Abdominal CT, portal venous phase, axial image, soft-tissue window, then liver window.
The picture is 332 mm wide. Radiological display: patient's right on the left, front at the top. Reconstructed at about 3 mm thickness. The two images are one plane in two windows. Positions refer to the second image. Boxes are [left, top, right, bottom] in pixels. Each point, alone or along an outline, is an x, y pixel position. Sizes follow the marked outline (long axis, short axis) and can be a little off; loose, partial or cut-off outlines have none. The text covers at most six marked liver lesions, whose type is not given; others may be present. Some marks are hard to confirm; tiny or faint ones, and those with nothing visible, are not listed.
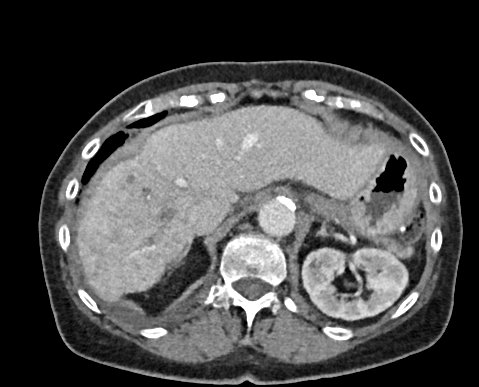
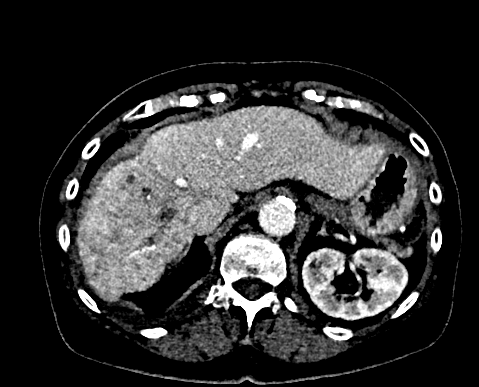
On this image: Two marked liver lesions are seen on this slice. (1) 9 mm hypoattenuating focal lesion in the right lobe, outline 164,209 171,210 172,215 170,218 165,219 160,216 160,213. (2) Hypoattenuating lesion, in the right lobe, at (130, 178). It is larger on the slices below.
Impression: Two liver lesions in the right lobe, the largest 9 mm on this slice.